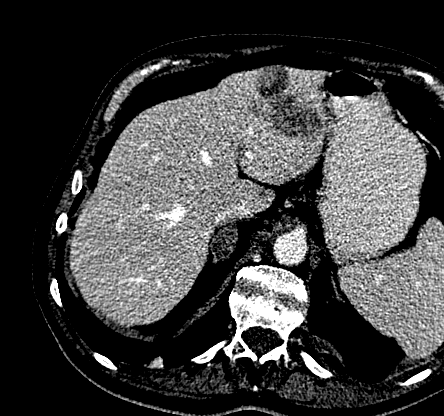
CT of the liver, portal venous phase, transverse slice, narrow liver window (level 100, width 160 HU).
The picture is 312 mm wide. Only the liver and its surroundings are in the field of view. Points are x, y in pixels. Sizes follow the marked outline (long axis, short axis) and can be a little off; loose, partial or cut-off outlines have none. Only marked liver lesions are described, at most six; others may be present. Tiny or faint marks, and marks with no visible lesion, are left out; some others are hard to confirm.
On this image: A lobulated hypoattenuating lesion is seen in the left lobe; it measures about 6.0 x 3.0 cm overall on this slice. Its attenuation is about 70 HU; the adjacent liver is about 110 HU. It could be a cluster of lesions or two adjacent lesions that have merged.
Conclusion: Lobulated hypoattenuating lesion in the left lobe, 6.0 cm on this slice.